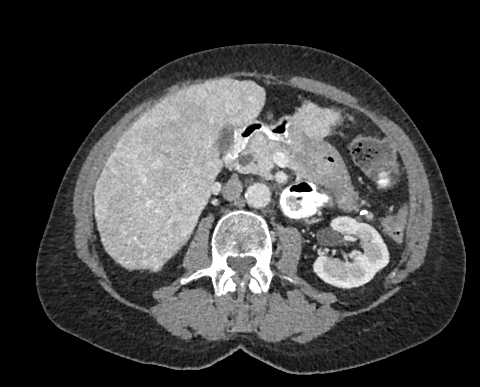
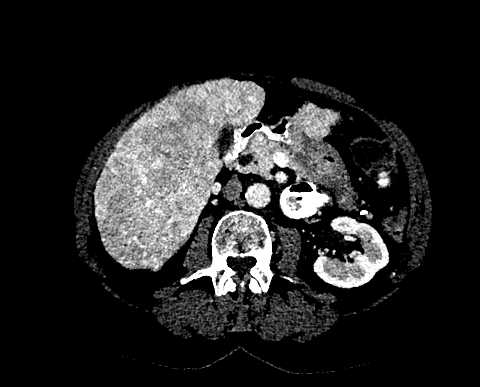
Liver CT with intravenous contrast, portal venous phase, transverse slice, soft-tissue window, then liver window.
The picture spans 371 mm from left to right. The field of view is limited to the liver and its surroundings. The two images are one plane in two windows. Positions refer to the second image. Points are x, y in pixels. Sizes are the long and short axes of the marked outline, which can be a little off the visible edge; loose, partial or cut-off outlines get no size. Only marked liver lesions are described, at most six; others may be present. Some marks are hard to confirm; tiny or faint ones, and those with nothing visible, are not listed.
Description: At least two marked liver lesions are seen on this slice. (1) Slightly hypoattenuating lesion in the liver, at (172, 138). (2) Mildly hypoattenuating lesion, in the right liver lobe, toward the back, at (133, 253). It is larger on the slices above. Lesion 1 measures about 115 HU against about 125 HU in the liver around it.
IMPRESSION: Multiple liver lesions.